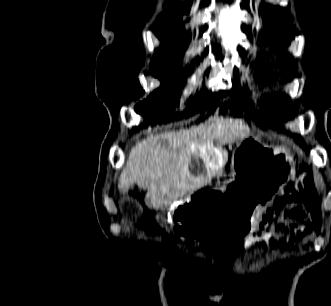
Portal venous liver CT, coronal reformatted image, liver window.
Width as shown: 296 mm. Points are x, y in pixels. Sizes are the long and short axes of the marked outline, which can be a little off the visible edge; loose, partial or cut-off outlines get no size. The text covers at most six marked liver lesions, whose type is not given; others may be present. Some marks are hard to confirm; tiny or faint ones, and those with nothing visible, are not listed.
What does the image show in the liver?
Hypoattenuating mass lesion in the left liver lobe.
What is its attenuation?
It measures about 70 HU against about 110 HU in the liver around it. It enhances unevenly, from about 50 to 130 HU. It could be a cluster of lesions or two adjacent lesions that have merged.
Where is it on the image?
It lies at (197, 167).